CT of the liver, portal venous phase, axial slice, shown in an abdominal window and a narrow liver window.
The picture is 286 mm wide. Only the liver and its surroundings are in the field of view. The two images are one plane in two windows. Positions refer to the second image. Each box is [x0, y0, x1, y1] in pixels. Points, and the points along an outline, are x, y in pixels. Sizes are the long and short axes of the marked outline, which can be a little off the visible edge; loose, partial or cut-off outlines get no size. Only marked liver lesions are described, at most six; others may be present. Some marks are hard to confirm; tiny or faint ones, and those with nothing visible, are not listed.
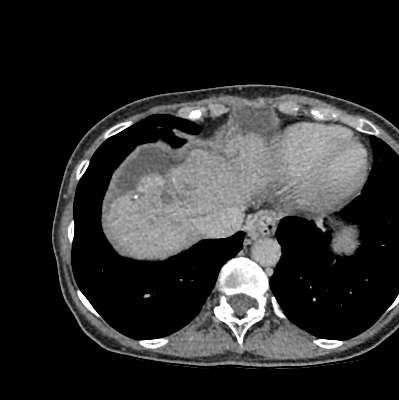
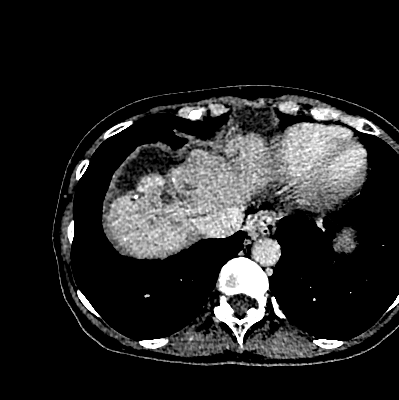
- Findings: There is a mass with heterogeneous contrast enhancement in the liver. It is larger on the slices below.
- Appearance: It enhances only in part, measuring from about 35 to 100 HU.
- Position: (170, 192).
- Impression: Mass with heterogeneous contrast enhancement in the liver on this slice.